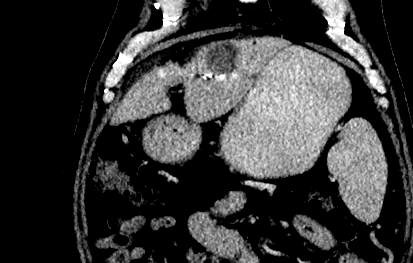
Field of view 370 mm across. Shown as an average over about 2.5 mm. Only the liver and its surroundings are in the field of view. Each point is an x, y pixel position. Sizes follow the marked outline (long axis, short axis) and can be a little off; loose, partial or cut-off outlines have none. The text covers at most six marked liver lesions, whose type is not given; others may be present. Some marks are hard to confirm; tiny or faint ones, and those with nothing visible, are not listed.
Portal venous CT of the liver, coronal reconstruction, narrow liver window (level 70, width 160 HU).
A hypoattenuating, poorly enhancing mass is seen in the liver; it measures about 3.2 x 3.1 cm on this plane. It measures about 40 HU against about 85 HU in the liver around it.